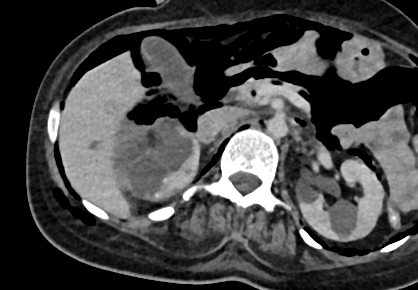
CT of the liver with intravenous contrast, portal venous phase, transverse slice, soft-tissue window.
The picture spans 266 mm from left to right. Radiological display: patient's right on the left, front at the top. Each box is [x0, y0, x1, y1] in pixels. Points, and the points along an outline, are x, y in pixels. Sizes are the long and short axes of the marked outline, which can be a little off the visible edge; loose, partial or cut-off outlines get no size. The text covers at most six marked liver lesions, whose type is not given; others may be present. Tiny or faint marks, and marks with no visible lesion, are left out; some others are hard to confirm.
Description: A hypoattenuating lesion is seen in the right lobe; it measures about 0.8 x 0.6 cm on this slice. Its edge follows 94,140 99,141 100,145 96,149 91,149 89,148 89,144.
IMPRESSION: Hypoattenuating lesion in the right lobe, 8 mm on this slice.